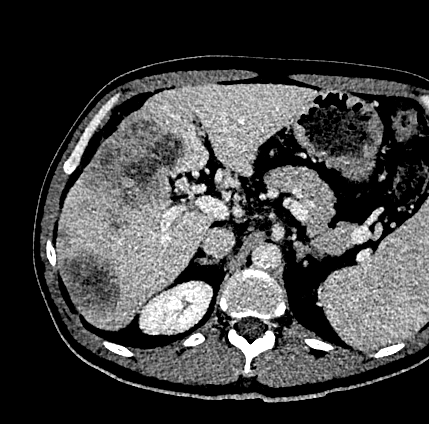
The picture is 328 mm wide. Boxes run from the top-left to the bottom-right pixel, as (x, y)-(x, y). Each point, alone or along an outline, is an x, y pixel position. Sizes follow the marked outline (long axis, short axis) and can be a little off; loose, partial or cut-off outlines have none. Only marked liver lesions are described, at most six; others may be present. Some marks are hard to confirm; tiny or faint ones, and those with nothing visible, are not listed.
CT abdomen with intravenous contrast, portal venous phase, axial image, liver window, W 160 L 70.
{"findings": "This slice shows four marked areas, which belong to three liver lesions. (1a) Poorly enhancing, hypoattenuating part, 81 by 62 mm, mainly in the right lobe, outline (138, 119) (152, 120) (163, 132) (173, 134) (179, 138) (183, 143) (184, 150) (183, 154) (172, 167) (163, 170) (164, 186) (159, 195) (149, 202) (130, 206) (124, 204) (103, 188) (90, 187) (86, 183) (86, 173) (103, 145) (111, 139) (122, 126). (2) 55 by 41 mm ovoid poorly enhancing, hypoattenuating mass lesion in the right liver lobe, toward the back, abutting the liver capsule, outline (83, 253) (94, 254) (100, 259) (109, 262) (117, 275) (119, 284) (119, 298) (114, 310) (111, 312) (102, 315) (96, 315) (85, 311) (77, 306) (70, 294) (61, 272) (61, 262) (65, 258). (1b) Hypoattenuating part in the right hepatic lobe, at (116, 223). (3) 10 by 6 mm hypoattenuating focal lesion in the right liver lobe, outline (61, 231) (64, 231) (67, 234) (67, 243) (60, 237).", "appearance": "Part 1a's attenuation is about 60 HU; the adjacent liver is about 90 HU.", "impression": "Multiple liver lesions in the right lobe, up to 8.1 cm here. All are hypoattenuating to the liver."}